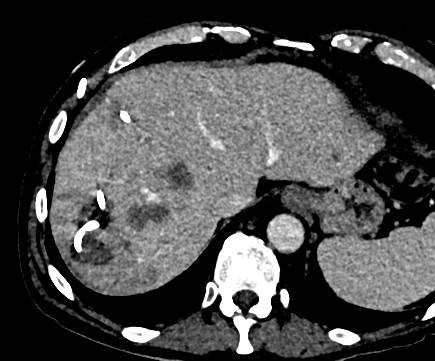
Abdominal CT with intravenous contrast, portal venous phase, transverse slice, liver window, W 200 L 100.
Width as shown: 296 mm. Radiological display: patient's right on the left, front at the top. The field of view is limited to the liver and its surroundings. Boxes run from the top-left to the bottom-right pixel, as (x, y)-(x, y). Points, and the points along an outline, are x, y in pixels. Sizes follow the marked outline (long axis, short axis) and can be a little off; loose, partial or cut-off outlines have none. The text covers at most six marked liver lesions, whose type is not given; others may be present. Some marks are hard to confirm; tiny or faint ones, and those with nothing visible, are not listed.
This slice shows at least four marked areas, which belong to at least two liver lesions. (1a) Lobulated heterogeneous part in the right lobe, toward the back, at (100, 244). (1b) 30 by 18 mm ovoid hypoattenuating part in the right lobe, within (127, 200)-(169, 229). (1c) 24 by 20 mm poorly enhancing, hypoattenuating part in the liver, within (158, 162)-(192, 189). (2) 8 mm hypoattenuating lesion in the left hepatic lobe, within (331, 150)-(341, 161). Part 1a's outline is notched, as when neighboring lesions touch. A markedly hyperattenuating focus of over 1000 HU lies within it at (91, 225).